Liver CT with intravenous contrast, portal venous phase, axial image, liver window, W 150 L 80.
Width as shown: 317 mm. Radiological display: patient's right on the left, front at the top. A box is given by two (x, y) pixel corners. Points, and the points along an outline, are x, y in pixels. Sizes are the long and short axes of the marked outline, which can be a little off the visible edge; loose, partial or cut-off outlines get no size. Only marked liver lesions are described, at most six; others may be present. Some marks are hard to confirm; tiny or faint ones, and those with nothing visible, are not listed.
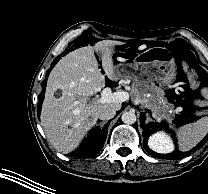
{"findings": "This slice shows three marked liver lesions. (1) Hypoattenuating, poorly enhancing lesion, 1.5 x 1.3 cm, in the right hepatic lobe, within (54, 89)-(61, 97). (2) Round hypoattenuating focal lesion in the right liver lobe, at (90, 118). It is larger on the slices below. (3) Hypoattenuating lesion, 0.5 cm, in the right hepatic lobe, toward the back, within (68, 126)-(70, 128). At this size, lesion 3 is too small to characterize.", "appearance": "Lesion 1 measures about 45 HU against about 95 HU in the liver around it.", "impression": "Multiple liver lesions in the right lobe, up to 1.5 cm here. All are hypoattenuating to the liver."}